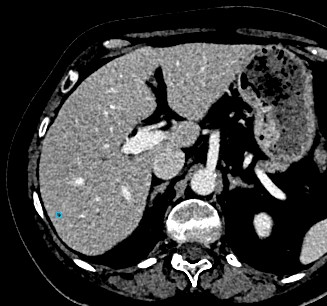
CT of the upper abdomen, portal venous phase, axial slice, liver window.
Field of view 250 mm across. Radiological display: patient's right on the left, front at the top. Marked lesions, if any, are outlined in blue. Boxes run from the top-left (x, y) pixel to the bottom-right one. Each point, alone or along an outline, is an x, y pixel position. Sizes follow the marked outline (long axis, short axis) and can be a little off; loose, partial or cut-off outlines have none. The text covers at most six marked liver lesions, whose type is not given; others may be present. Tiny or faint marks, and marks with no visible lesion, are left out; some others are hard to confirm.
- Findings: Hypoattenuating lesion in the right lobe, toward the back, about 0.3 cm. At this size it is too small to characterize.
- Impression: Hypoattenuating lesion, 3 mm, in the right lobe.